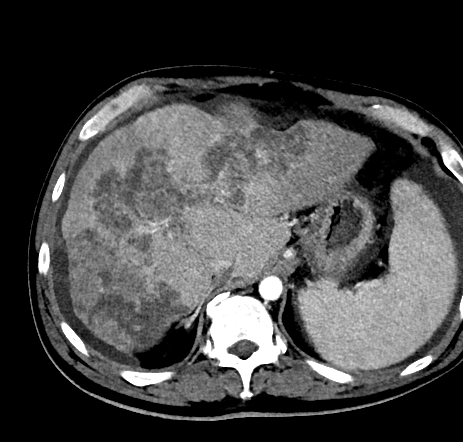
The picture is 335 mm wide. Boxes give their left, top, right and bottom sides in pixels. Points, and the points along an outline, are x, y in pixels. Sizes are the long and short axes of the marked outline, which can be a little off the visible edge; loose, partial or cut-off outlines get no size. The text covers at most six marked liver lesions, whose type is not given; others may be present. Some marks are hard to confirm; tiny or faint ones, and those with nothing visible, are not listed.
CT of the upper abdomen, axial image, liver window.
On this image: This slice shows three marked areas that join into one lesion outside it. (1a) Hypoattenuating part, 9.8 x 5.3 cm, in the right lobe, outline (85, 229) (96, 230) (112, 248) (117, 261) (135, 268) (149, 289) (152, 289) (157, 282) (165, 283) (178, 293) (181, 303) (187, 309) (183, 315) (168, 321) (149, 344) (138, 345) (127, 336) (104, 333) (92, 327) (76, 310) (71, 283) (71, 243) (74, 236). (1b) Hypoattenuating part mostly in the right hepatic lobe, 8.5 x 7.6 cm overall, outline (141, 147) (165, 149) (173, 183) (198, 199) (178, 211) (188, 227) (184, 235) (171, 230) (167, 219) (142, 218) (137, 222) (134, 230) (151, 236) (149, 264) (123, 237) (99, 223) (90, 195) (104, 170) (114, 168) (123, 173). (1c) Large lobulated hypoattenuating part, in the left lobe, at (270, 147). Part 1a measures about 55 HU against about 80 HU in the liver around it.